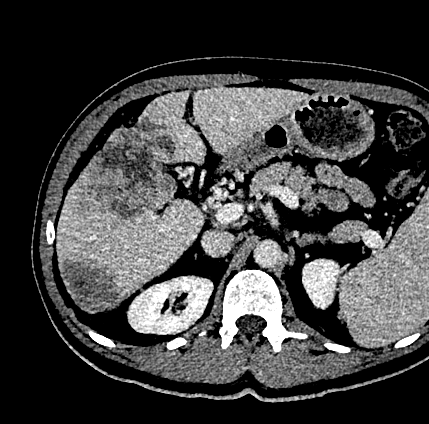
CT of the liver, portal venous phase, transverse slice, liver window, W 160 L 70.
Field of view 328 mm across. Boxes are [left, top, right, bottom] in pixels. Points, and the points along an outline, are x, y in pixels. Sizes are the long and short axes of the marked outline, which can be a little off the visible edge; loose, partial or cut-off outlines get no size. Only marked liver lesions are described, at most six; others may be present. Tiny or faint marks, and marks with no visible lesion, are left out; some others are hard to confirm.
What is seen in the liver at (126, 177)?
Hypoattenuating, poorly enhancing lesion mostly in the right hepatic lobe, abutting the liver capsule, about 8.7 x 6.3 cm. It measures about 55 HU against about 90 HU in the liver around it.
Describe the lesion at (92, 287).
Hypoattenuating, poorly enhancing lesion in the right hepatic lobe, posteriorly, abutting the liver capsule, about 5.0 x 3.4 cm. Its attenuation is about 50 HU; the adjacent liver is about 90 HU.